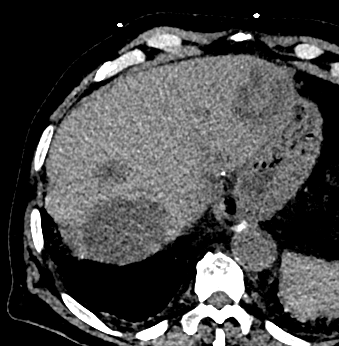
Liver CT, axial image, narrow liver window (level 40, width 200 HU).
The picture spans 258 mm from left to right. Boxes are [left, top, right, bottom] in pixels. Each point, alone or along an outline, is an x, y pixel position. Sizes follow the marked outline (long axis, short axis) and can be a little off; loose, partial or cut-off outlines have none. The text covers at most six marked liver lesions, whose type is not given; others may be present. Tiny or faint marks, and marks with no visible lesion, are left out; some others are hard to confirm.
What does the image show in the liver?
This slice shows at least four marked liver lesions. (1) 68 by 50 mm oval lesion in the right lobe, abutting the liver capsule, outline 117,198 143,198 156,202 165,210 163,241 159,244 151,245 143,256 121,263 108,262 91,257 86,252 82,242 84,225 95,206 101,202 110,201. (2) 48 by 40 mm lesion in the left hepatic lobe, outline 255,65 264,67 271,74 283,77 288,82 291,89 290,97 283,108 275,114 267,123 258,127 250,126 236,116 233,112 233,104 236,98 236,91 247,81 249,71. (3) 22 by 17 mm oval focal lesion in the right lobe, outline 110,160 117,161 122,165 125,174 123,180 118,182 101,181 97,176 98,168. (4) Lesion in the liver, abutting the liver capsule, at (213, 183).